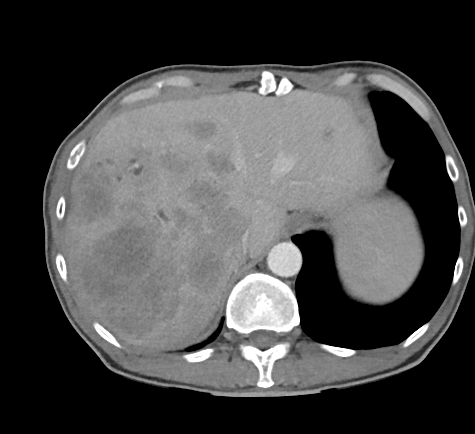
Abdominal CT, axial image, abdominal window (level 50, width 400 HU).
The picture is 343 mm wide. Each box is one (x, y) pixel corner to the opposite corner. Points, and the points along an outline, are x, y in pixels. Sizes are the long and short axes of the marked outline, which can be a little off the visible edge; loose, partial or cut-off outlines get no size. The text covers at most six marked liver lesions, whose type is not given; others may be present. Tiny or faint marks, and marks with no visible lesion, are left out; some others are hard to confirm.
{"findings": "There are four marked areas on this slice; they are parts of three liver lesions. (1a) Large hypoattenuating part mainly in the right lobe, at (131, 273). (1b) Oval hypoattenuating part, 42 by 27 mm, in the right hepatic lobe, outline 97,164 104,166 112,176 113,181 111,187 111,197 113,202 113,210 106,216 89,221 84,219 79,213 75,182 77,176 81,172. (2) Hypoattenuating lesion, 20 by 14 mm, mostly in the left hepatic lobe, outline 201,121 210,122 215,127 213,135 205,140 199,139 188,128 188,125. (3) Hypoattenuating lesion in the left hepatic lobe, at (328, 132).", "appearance": "Part 1a is hypoattenuating to the liver parenchyma by about 25 HU (60 versus 85 HU). It could be a cluster of lesions or two adjacent lesions that have merged.", "impression": "Multiple liver lesions in both lobes. All are hypoattenuating to the liver."}